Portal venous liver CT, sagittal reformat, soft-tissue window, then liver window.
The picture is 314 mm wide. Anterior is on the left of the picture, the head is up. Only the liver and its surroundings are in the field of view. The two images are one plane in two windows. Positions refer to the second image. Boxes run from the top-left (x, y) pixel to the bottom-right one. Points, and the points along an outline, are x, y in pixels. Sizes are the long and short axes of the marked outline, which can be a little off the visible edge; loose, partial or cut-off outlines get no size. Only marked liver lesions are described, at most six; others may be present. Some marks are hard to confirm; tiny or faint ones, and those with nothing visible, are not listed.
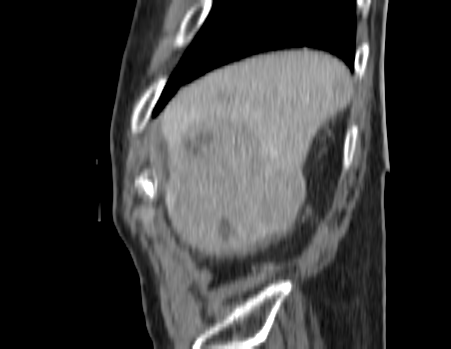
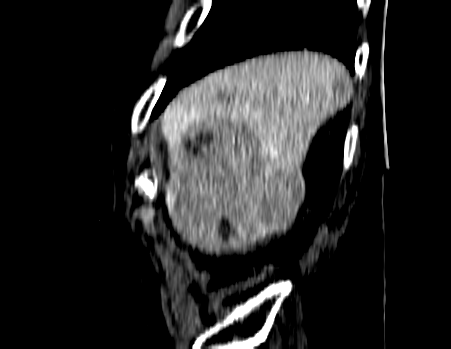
Description: This plane shows three marked liver lesions. (1) Large hypoattenuating mass, in the right hepatic lobe, at (225, 194). (2) 16 x 13 mm hypoattenuating focal lesion in the right hepatic lobe, posteriorly, within (328, 79) to (346, 100). (3) Hypoattenuating lesion in the right lobe, at (223, 97). Lesion 1's attenuation is about 80 HU; the adjacent liver is about 110 HU.
IMPRESSION: Three liver lesions in the right lobe on this plane. All are hypoattenuating to the liver.